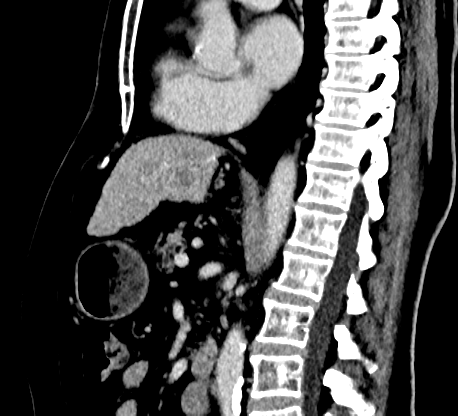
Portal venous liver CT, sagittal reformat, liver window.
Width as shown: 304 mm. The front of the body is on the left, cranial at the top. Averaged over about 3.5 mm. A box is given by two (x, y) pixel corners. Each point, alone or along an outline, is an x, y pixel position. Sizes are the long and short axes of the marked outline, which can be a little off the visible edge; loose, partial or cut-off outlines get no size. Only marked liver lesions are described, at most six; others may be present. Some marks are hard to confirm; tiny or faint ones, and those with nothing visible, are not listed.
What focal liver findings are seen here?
A hypoattenuating lesion is seen in the left hepatic lobe; it measures about 1.3 x 1.0 cm on this plane.
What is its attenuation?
Its attenuation is about 65 HU; the adjacent liver is about 90 HU.
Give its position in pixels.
Its outline runs through (181, 169) (187, 169) (190, 172) (191, 181) (188, 186) (178, 183) (176, 175) (178, 170).